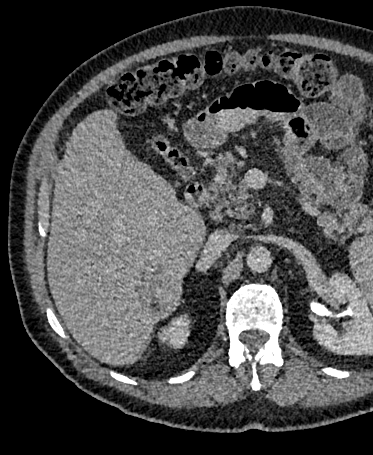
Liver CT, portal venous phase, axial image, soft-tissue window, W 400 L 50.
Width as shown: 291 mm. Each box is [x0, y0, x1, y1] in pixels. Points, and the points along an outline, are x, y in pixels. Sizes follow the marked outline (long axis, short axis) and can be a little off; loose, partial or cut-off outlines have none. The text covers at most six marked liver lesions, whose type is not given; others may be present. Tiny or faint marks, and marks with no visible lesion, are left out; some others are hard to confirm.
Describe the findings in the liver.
Hypoattenuating mass lesion in the right hepatic lobe.
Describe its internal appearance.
Its attenuation is about 55 HU; the adjacent liver is about 75 HU. It is partially enhancing, ranging from about 5 to 95 HU.
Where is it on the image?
Location on the image: (156, 292).